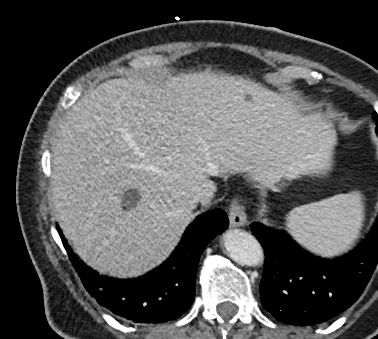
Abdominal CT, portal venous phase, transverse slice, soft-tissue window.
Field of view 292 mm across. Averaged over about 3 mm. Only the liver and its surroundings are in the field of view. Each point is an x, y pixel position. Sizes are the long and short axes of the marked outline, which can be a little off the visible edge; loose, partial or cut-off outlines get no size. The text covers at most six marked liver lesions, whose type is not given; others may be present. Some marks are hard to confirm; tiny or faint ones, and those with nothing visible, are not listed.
FINDINGS: Three marked liver lesions are seen on this slice. (1) 19 by 14 mm ovoid hypoattenuating lesion in the right liver lobe, at (130, 198). (2) 10 by 8 mm ovoid hypoattenuating lesion in the left lobe, at (283, 182). (3) Hypoattenuating focal lesion, 7 mm, in the left lobe, at (248, 97). At this size, lesion 3 is too small to characterize. Lesion 1 is hypoattenuating to the liver parenchyma by about 85 HU (5 versus 90 HU). Its margin is well defined.
Conclusion: Multiple liver lesions in both lobes, up to 1.9 cm here. All are hypoattenuating to the liver.